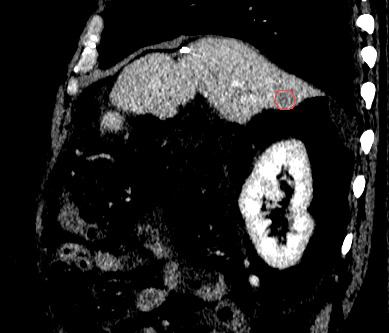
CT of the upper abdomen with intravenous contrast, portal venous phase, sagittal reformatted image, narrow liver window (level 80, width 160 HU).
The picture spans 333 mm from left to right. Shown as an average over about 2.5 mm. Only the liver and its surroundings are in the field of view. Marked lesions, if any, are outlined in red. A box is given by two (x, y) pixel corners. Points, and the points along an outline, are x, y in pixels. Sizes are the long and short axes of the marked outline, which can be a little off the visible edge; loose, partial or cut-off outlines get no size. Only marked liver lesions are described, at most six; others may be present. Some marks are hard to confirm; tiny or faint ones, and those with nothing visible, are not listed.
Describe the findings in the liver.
Rounded hypoattenuating lesion in the liver, abutting the liver capsule, about 1.8 x 1.6 cm.
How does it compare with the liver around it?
It measures about 75 HU against about 100 HU in the liver around it.